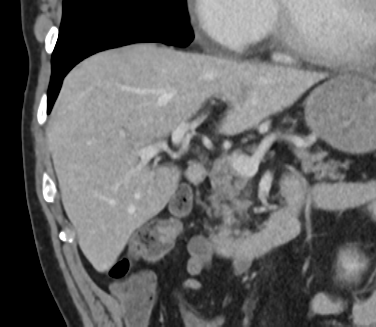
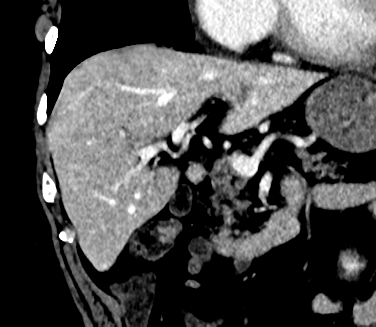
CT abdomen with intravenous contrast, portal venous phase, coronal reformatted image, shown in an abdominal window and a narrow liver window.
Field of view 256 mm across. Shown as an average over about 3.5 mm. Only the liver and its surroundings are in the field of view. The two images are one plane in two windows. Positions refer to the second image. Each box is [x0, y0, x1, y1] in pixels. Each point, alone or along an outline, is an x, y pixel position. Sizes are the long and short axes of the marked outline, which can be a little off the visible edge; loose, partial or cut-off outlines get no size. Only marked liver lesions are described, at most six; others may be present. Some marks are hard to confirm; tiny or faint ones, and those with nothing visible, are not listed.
Findings: There is a hypoattenuating focal lesion in the left hepatic lobe, measuring about 8 x 6 mm. At this size it is too small to characterize. Its outline runs through 242,85 248,85 250,87 245,96 243,96 241,92.
IMPRESSION: Hypoattenuating focal lesion in the left hepatic lobe, 8 mm on this plane.